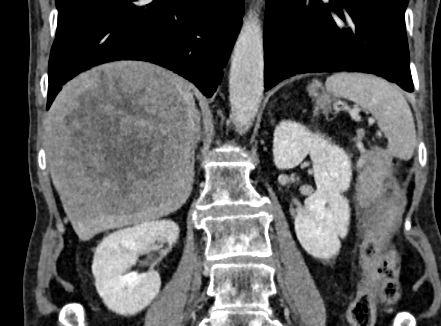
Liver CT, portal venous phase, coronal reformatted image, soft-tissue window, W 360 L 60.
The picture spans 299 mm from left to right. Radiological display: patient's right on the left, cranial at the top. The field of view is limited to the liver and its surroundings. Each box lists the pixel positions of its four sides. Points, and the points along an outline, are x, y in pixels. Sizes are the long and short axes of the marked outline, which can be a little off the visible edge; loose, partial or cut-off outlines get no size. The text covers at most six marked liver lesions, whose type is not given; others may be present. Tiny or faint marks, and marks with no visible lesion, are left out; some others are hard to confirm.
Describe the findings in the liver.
This plane shows a large hypoattenuating lesion in the right lobe.
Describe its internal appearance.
It is hypoattenuating to the liver parenchyma by about 30 HU (50 versus 80 HU). It enhances only in part, measuring from about 15 to 75 HU.
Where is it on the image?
It lies at (120, 146).